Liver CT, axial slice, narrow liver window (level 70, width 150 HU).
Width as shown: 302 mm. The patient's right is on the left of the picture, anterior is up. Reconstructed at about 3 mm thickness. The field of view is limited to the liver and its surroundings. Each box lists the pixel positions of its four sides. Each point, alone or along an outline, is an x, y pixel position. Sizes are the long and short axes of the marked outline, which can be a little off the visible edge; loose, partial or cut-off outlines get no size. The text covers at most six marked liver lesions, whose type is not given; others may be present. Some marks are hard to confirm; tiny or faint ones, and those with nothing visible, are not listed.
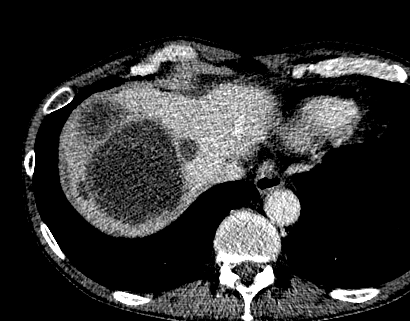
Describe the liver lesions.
There is a hypoattenuating lesion mostly in the right hepatic lobe, measuring about 104 by 83 mm.
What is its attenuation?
It measures about 30 HU against about 85 HU in the liver around it.
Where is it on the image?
Outline: (93, 99) (118, 103) (125, 109) (128, 121) (155, 120) (175, 140) (186, 138) (194, 141) (197, 147) (194, 157) (181, 163) (184, 192) (176, 210) (131, 225) (114, 219) (92, 199) (79, 194) (78, 184) (85, 176) (95, 146) (77, 138) (76, 121) (79, 109).